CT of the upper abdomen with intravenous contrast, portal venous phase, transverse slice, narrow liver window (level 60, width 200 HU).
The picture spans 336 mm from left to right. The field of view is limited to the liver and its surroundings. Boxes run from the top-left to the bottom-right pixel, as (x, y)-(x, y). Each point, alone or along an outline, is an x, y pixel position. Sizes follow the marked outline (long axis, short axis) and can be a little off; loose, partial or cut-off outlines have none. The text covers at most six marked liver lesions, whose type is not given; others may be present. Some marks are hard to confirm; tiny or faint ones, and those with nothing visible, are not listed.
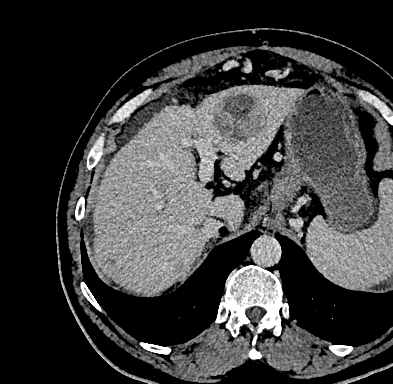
{"findings": "A hypoattenuating, poorly enhancing lesion is seen in the left hepatic lobe; it measures about 45 by 42 mm on this slice.", "appearance": "It is hypoattenuating to the liver parenchyma by about 35 HU (50 versus 85 HU).", "position": "(233, 94) (247, 94) (251, 96) (256, 101) (264, 115) (263, 128) (257, 134) (251, 136) (246, 140) (232, 141) (221, 134) (213, 124) (213, 115) (217, 108) (224, 98).", "impression": "Hypoattenuating, poorly enhancing lesion in the left hepatic lobe, up to 4.5 cm here."}